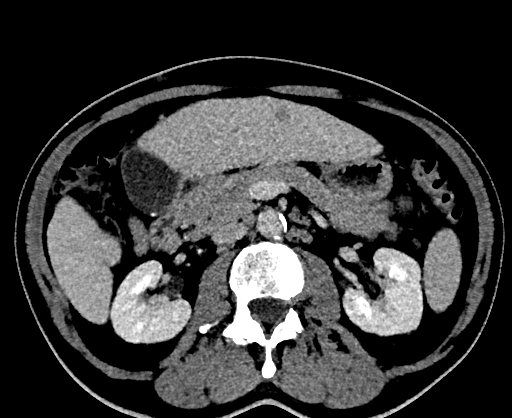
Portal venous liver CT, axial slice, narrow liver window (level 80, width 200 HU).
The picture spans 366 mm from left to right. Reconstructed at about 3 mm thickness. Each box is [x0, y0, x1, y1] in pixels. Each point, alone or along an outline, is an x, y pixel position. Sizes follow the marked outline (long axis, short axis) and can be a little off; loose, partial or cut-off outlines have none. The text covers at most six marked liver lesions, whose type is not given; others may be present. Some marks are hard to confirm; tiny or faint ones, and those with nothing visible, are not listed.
FINDINGS: Hypoattenuating lesion in the left liver lobe, about 10 by 9 mm. It measures about 75 HU against about 100 HU in the liver around it. Position: [276, 108, 288, 120].
IMPRESSION: Hypoattenuating lesion in the left liver lobe, 1.0 cm on this slice.